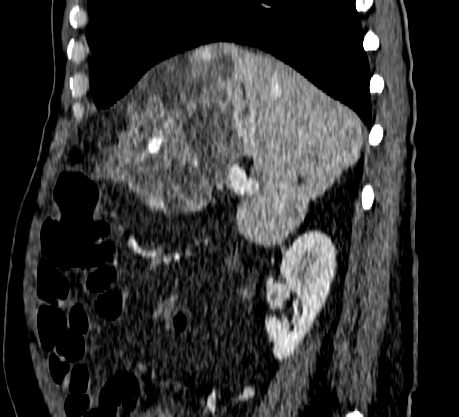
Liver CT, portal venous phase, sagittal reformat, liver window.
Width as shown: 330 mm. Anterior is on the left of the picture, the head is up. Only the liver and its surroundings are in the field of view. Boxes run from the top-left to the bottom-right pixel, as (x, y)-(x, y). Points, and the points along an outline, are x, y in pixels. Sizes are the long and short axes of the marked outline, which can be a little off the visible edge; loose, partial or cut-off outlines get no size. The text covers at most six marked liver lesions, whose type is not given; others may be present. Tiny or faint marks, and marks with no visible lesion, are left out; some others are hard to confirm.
FINDINGS: Two focal liver lesions are marked on this plane. (1) Large hypoattenuating mass lesion in the liver, at (206, 143). (2) Hypoattenuating focal lesion, in the right lobe, posteriorly, at (294, 212). Only its margin lies in this plane. Lesion 1 is hypoattenuating to the liver parenchyma by about 40 HU (60 versus 100 HU). It enhances only in part, measuring from about 35 to 90 HU. It could be a cluster of lesions or two adjacent lesions that have merged.
IMPRESSION: Multiple liver lesions.